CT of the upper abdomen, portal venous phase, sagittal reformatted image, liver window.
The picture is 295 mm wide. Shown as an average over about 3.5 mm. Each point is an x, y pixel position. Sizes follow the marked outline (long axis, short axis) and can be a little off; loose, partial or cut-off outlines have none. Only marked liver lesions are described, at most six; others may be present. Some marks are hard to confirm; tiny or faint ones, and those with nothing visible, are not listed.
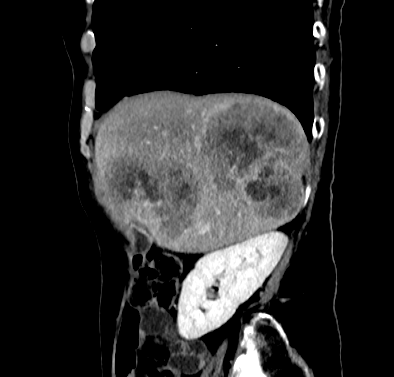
{"findings": "This plane shows two marked liver lesions. (1) Hypoattenuating mass lesion, 96 by 72 mm, in the right hepatic lobe, at (252, 140). (2) Lobulated hypoattenuating mass lesion, 76 by 51 mm overall, mainly in the right lobe, at (171, 188).", "appearance": "Lesion 1 measures about 60 HU against about 85 HU in the liver around it. It enhances only in part, measuring from about 30 to 85 HU.", "impression": "Two liver lesions in the right lobe, the largest 9.6 cm on this plane."}